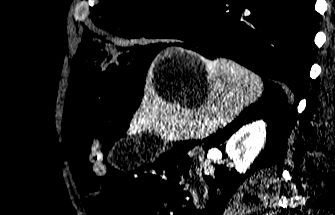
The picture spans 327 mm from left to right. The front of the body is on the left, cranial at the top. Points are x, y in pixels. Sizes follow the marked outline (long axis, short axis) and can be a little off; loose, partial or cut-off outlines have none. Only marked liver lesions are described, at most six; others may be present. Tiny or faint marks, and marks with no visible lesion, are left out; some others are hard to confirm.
Abdominal CT, portal venous phase, sagittal reformatted image, liver window, W 150 L 90.
{"findings": "A round hypoattenuating lesion is seen in the liver; it measures about 66 x 55 mm on this plane.", "appearance": "Its attenuation is about 25 HU; the adjacent liver is about 100 HU.", "impression": "Round hypoattenuating lesion in the liver, up to 6.6 cm here."}